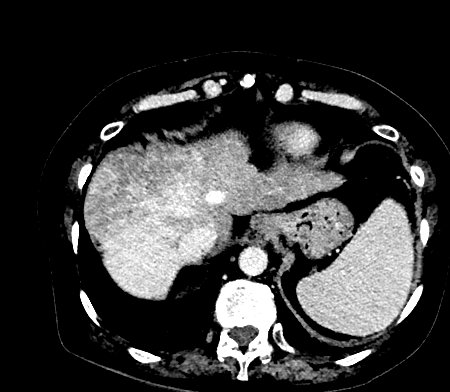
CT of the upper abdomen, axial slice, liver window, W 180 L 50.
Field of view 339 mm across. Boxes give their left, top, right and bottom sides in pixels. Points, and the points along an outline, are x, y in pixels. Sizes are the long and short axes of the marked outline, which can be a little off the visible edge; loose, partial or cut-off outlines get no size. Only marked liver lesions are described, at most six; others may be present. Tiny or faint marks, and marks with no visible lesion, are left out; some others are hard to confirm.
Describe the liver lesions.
A large lesion is seen mostly in the right hepatic lobe.
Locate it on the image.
Location on the image: (153, 178).